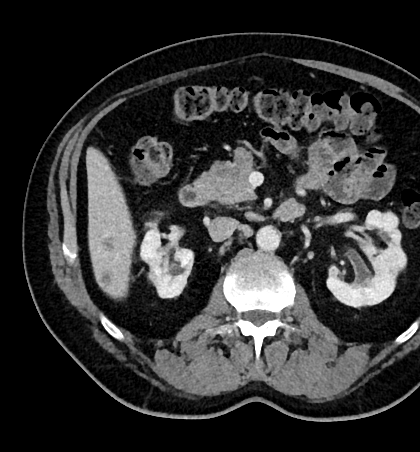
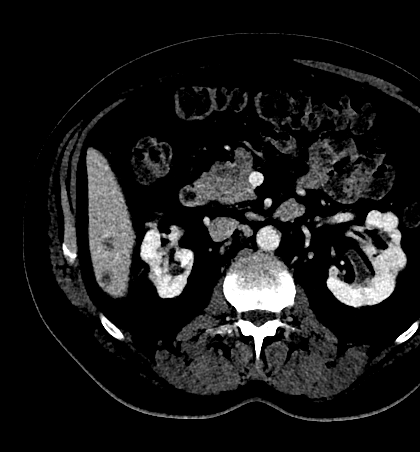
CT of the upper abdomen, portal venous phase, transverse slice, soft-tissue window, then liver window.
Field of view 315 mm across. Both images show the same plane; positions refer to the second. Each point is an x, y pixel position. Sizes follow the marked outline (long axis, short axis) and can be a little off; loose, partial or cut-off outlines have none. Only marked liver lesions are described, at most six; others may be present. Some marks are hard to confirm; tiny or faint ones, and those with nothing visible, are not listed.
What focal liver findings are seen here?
Two focal liver lesions are marked on this slice. (1) 11 x 10 mm rounded hypoattenuating, poorly enhancing focal lesion in the right lobe, at (106, 277). (2) Rounded hypoattenuating lesion, 10 x 9 mm, in the right hepatic lobe, at (108, 243).
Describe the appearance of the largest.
Lesion 1 measures about 55 HU against about 110 HU in the liver around it.